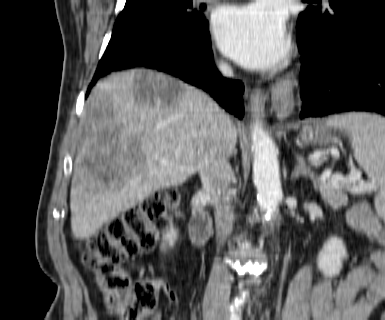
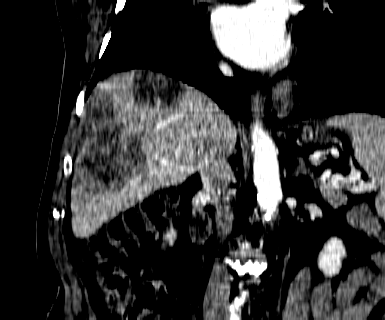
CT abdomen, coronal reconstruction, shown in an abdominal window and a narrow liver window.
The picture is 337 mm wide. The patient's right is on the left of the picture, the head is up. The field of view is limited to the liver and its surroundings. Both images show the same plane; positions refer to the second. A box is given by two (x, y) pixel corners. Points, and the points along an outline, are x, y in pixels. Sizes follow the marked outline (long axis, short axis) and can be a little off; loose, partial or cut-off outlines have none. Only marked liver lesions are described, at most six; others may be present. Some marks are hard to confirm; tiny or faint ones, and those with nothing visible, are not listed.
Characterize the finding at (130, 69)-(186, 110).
Hypoattenuating mass in the right hepatic lobe, about 5.0 x 3.7 cm. It measures about 45 HU against about 105 HU in the liver around it. It is heterogeneous, ranging from about 20 to 80 HU.
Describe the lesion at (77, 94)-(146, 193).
Hypoattenuating mass lesion in the right liver lobe, about 8.9 x 5.7 cm. Its attenuation is about 60 HU; the adjacent liver is about 105 HU.